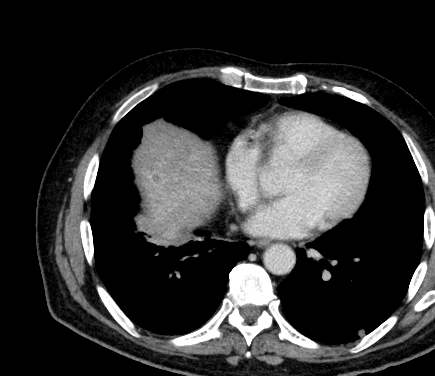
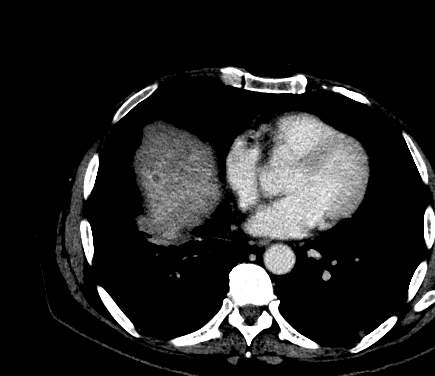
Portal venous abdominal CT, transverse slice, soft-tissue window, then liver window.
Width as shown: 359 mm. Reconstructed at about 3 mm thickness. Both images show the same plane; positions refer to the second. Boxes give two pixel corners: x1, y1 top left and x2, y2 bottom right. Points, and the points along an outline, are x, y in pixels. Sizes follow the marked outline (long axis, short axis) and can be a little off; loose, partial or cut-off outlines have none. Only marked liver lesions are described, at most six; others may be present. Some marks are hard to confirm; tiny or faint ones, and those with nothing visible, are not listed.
- Findings: This slice shows a hypoattenuating lesion in the liver. This slice passes near its upper end.
- Appearance: Its attenuation is about 70 HU; the adjacent liver is about 95 HU.
- Position: (209, 199).
- Impression: Hypoattenuating lesion in the liver on this slice.